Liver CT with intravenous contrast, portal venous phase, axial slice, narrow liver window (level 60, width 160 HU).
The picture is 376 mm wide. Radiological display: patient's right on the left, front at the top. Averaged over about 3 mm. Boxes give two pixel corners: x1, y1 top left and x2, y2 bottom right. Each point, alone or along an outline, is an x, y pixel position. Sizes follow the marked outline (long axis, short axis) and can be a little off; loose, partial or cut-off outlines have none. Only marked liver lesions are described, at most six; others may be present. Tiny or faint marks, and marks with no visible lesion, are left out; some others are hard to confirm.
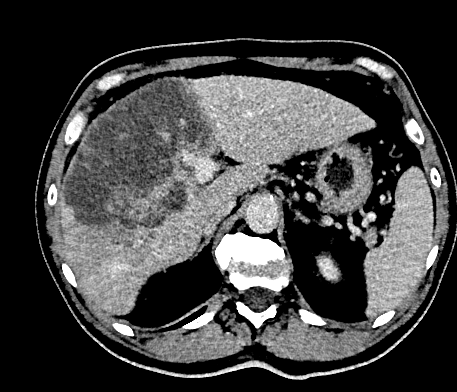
FINDINGS: Poorly enhancing, hypoattenuating lesion mainly in the right lobe, subcapsular, about 144 x 101 mm. It is hypoattenuating to the liver parenchyma by about 45 HU (35 versus 80 HU). It lies within x1=63 y1=78 x2=214 y2=234.
Impression: Poorly enhancing, hypoattenuating lesion mainly in the right lobe, 14.4 cm on this slice.